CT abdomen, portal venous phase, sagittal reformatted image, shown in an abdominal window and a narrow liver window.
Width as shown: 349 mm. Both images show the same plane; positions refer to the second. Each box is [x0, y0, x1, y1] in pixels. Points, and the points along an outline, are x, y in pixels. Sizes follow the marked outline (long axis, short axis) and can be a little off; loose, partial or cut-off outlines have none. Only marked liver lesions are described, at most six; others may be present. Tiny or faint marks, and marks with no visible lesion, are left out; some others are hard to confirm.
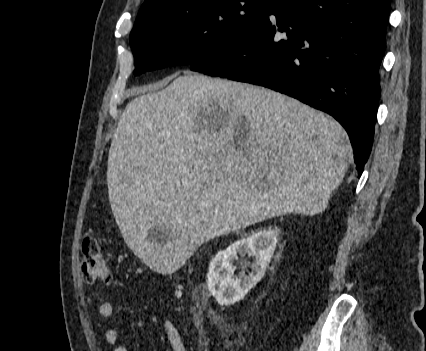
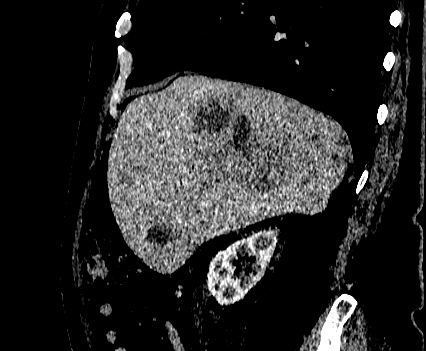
- Findings: This plane shows three marked areas, which belong to two liver lesions. (1a) Large lobulated mildly hypoattenuating part mainly in the right lobe, at (243, 143). (2) Hypoattenuating lesion, 2.2 x 1.8 cm, in the liver, within [146, 224, 172, 245]. (1b) Hypoattenuating part, in the right liver lobe, toward the back, at (335, 158).
- Appearance: Part 1a's attenuation is about 70 HU; the adjacent liver is about 85 HU. It enhances only in part, measuring from about 25 to 100 HU. Its outline is notched, as when neighboring lesions touch.
- Impression: Multiple liver lesions. All are hypoattenuating to the liver.